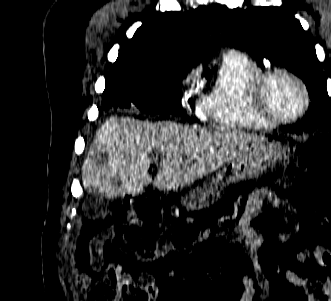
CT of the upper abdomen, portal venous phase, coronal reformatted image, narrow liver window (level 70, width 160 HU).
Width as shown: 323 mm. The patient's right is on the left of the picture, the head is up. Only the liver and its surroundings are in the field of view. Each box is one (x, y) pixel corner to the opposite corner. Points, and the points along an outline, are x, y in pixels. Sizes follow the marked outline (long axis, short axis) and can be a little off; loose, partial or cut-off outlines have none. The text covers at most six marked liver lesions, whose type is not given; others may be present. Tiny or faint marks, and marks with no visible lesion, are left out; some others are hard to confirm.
Description: This plane shows at least three marked liver lesions. (1) Poorly enhancing, hypoattenuating lesion in the right lobe, at (100, 158). This plane passes near its edge. (2) Poorly enhancing, hypoattenuating lesion, in the liver, at (156, 156). (3) 13 x 12 mm rounded hypoattenuating focal lesion in the right hepatic lobe, outline 111,176 119,176 121,178 121,183 118,187 113,187 111,185 109,181. Lesion 1 measures about 50 HU against about 80 HU in the liver around it.
Impression: Multiple liver lesions. All are hypoattenuating to the liver.